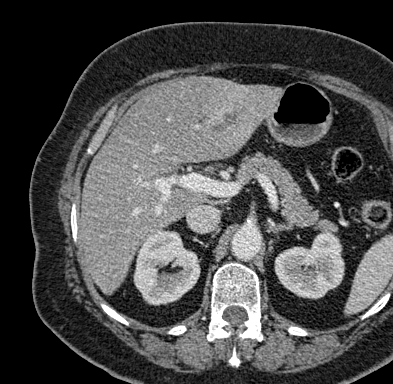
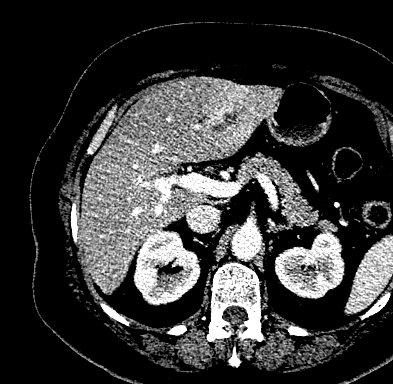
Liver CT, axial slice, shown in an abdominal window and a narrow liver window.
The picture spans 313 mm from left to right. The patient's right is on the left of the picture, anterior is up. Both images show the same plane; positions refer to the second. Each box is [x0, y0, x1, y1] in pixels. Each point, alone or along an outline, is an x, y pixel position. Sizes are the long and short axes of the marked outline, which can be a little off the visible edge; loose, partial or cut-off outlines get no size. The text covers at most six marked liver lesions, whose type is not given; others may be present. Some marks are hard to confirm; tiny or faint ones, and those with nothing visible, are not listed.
On this image: This slice shows a hypoattenuating lesion in the left lobe. It measures about 60 HU against about 80 HU in the liver around it. It lies at (224, 117).
Conclusion: Hypoattenuating lesion in the left lobe.